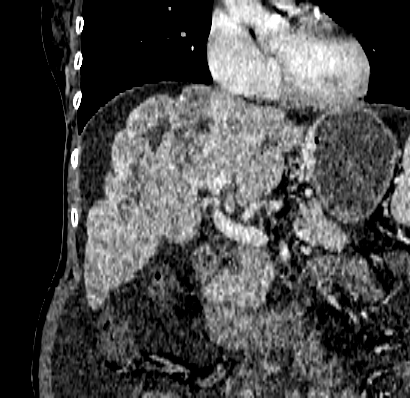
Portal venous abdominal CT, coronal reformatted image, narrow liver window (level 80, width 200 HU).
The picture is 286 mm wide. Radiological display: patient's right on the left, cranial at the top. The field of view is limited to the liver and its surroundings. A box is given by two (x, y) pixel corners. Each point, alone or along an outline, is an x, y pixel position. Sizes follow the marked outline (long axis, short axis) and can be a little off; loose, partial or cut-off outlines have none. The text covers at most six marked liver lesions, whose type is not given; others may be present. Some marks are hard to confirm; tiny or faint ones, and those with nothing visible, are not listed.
Large hypoattenuating lesion mostly in the right hepatic lobe. It is hypoattenuating to the liver parenchyma by about 25 HU (80 versus 105 HU). It enhances only in part, measuring from about 35 to 115 HU. Its outline is notched, as when neighboring lesions touch. Position: (176, 126).